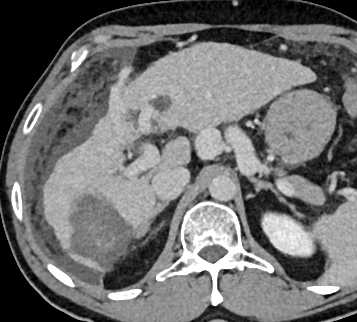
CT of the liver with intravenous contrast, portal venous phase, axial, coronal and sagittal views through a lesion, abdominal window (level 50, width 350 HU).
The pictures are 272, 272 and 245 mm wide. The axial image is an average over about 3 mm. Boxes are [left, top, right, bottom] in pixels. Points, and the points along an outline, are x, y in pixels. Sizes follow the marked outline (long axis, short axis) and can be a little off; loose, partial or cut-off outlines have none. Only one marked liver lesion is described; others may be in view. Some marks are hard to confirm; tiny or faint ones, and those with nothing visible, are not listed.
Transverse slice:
There is a hypoattenuating lesion in the liver, measuring about 15 x 12 mm. It is hypoattenuating to the liver parenchyma by about 90 HU (20 versus 110 HU). It is well circumscribed. Its outline runs through 158,96 165,96 169,99 170,103 167,109 159,111 153,107 151,101.
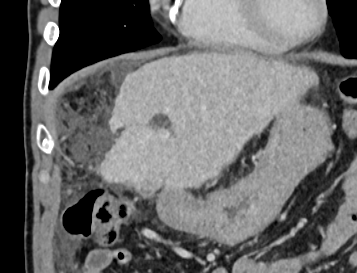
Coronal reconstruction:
16 x 13 mm. Outline: 159,113 165,114 168,118 170,122 168,128 158,129 152,124 152,117 155,114.
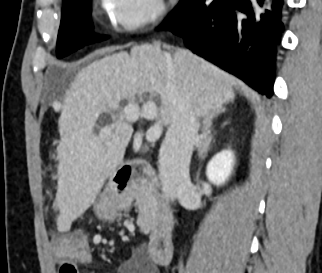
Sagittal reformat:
19 x 11 mm. Its outline runs through 104,112 110,114 112,121 109,125 104,126 96,134 94,133 94,126 100,114.
Conclusion: Hypoattenuating lesion in the liver.